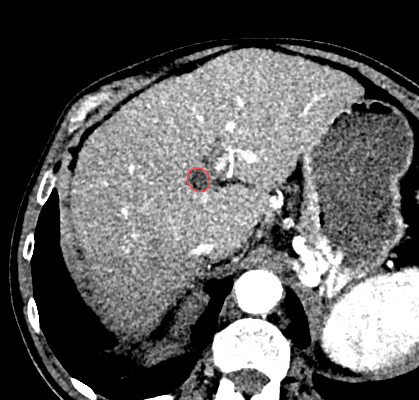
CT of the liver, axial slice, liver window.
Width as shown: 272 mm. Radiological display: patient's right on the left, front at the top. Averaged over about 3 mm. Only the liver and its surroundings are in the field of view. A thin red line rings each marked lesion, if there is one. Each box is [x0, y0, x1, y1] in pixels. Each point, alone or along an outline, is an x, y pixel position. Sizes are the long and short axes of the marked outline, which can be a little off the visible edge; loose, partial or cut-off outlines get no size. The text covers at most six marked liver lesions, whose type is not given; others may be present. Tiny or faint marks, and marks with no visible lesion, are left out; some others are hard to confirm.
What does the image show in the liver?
This slice shows a round hypoattenuating focal lesion in the liver, about 15 x 13 mm.
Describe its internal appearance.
It measures about 10 HU against about 60 HU in the liver around it.